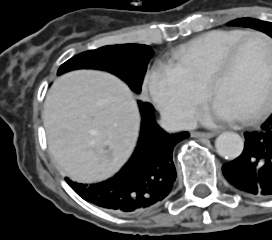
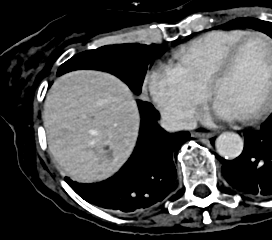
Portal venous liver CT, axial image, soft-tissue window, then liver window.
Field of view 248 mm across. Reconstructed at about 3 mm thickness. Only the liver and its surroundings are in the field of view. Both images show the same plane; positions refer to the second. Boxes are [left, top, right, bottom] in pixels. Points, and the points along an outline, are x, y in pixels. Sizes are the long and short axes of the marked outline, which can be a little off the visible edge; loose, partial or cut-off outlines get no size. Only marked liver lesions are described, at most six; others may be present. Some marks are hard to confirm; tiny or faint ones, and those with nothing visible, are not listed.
Findings: Hypoattenuating lesion in the right hepatic lobe. It is hypoattenuating to the liver parenchyma by about 30 HU (80 versus 110 HU). It lies at (108, 154).
Impression: Hypoattenuating lesion in the right hepatic lobe.